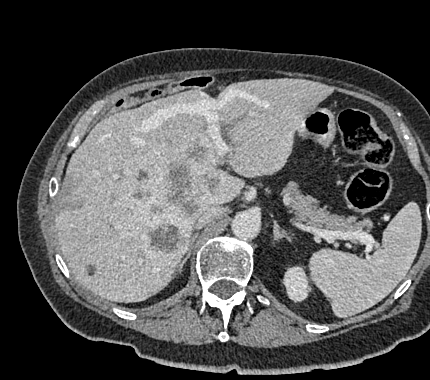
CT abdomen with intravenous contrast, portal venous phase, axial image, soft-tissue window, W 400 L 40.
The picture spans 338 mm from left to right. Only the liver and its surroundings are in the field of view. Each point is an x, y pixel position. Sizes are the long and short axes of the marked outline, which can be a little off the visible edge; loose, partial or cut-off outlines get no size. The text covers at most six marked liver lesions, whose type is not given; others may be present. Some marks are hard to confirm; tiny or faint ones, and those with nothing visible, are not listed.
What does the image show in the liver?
This slice shows at least seven marked areas, which belong to at least three liver lesions. (1a) Lobulated hypoattenuating part, in the liver, at (182, 187). It is larger on the slices above. (1b) Hypoattenuating part mainly in the right lobe, at (167, 238). It is larger on the slices above. (2) Hypoattenuating lesion, in the right liver lobe, at (69, 199). (1c) Round poorly enhancing, hypoattenuating part, in the left lobe, at (197, 153). This slice passes near its lower end. (1d) Hypoattenuating part, in the right hepatic lobe, at (141, 194). This slice passes near its lower end. (1e) Hypoattenuating part in the right liver lobe, at (143, 176). It is larger on the slices above.
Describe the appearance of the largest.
Part 1a's attenuation is about 65 HU; the adjacent liver is about 120 HU. It enhances only in part, measuring from about 30 to 120 HU. It could be a cluster of lesions or two adjacent lesions that have merged.